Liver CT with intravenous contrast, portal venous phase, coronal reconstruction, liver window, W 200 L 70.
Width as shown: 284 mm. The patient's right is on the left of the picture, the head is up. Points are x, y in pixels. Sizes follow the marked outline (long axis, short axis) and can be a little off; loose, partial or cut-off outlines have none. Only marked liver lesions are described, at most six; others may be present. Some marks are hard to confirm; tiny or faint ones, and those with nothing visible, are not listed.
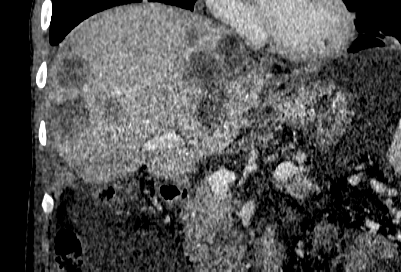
This plane shows three marked areas, which belong to two liver lesions. (1a) Large hypoattenuating, poorly enhancing part, in the liver, at (212, 70). (2) Lobulated hypoattenuating, poorly enhancing lesion, 60 x 31 mm overall, in the right liver lobe, at (67, 117). (1b) 14 x 14 mm hypoattenuating, poorly enhancing part in the right liver lobe, at (111, 107). Part 1a measures about 40 HU against about 80 HU in the liver around it. Its outline is notched, as when neighboring lesions touch.